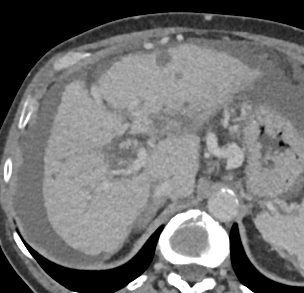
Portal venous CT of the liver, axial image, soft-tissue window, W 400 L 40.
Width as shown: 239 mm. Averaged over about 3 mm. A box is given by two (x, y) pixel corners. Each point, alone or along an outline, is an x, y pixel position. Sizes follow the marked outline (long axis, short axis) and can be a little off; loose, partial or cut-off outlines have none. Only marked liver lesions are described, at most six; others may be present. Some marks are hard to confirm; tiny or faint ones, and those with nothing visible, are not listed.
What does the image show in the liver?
Four marked liver lesions are seen on this slice. (1) Hypoattenuating lesion in the left lobe, at (186, 123). (2) 14 x 12 mm hypoattenuating focal lesion in the left hepatic lobe, within (156, 50)-(170, 66). (3) Hypoattenuating lesion in the left lobe, at (178, 75). This slice passes near its upper end. (4) Hypoattenuating focal lesion, 4 mm, in the right hepatic lobe, within (51, 174)-(55, 178). Lesions 3 and 4 are too small to characterize.